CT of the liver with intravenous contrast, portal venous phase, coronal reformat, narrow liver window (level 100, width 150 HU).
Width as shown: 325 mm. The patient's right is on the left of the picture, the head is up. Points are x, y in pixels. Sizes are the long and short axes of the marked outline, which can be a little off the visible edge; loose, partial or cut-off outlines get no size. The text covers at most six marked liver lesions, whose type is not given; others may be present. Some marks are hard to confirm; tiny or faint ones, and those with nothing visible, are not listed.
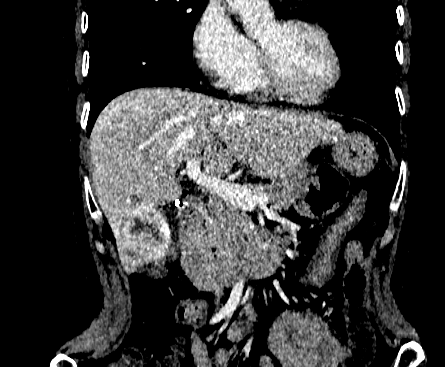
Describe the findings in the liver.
One marked liver lesion appears as two separate parts on this plane. (1a) Part with heterogeneous contrast enhancement in the right hepatic lobe, at (150, 235). (1b) Hypoattenuating part, 6 mm, in the right lobe, at (132, 254).
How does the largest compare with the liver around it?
Part 1a's values run from about 55 to 140 HU.